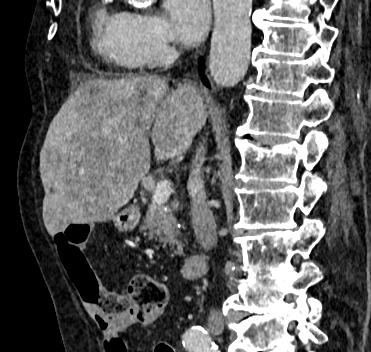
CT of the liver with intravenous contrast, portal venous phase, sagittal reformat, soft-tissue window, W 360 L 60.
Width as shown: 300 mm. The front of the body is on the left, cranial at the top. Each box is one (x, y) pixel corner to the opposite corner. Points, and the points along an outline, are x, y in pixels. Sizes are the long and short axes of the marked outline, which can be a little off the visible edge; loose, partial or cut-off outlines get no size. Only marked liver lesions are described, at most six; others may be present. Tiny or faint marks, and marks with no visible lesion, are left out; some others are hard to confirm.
Description: A large hypoattenuating mass lesion is seen mostly in the left hepatic lobe. It is hypoattenuating to the liver parenchyma by about 25 HU (70 versus 95 HU). It could be a cluster of lesions or two adjacent lesions that have merged. Location on the image: (96, 191).
Impression: Large hypoattenuating mass lesion mostly in the left hepatic lobe on this plane.